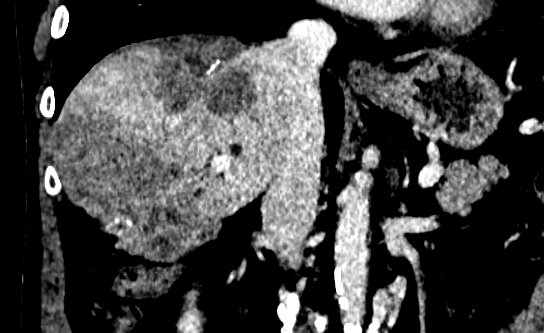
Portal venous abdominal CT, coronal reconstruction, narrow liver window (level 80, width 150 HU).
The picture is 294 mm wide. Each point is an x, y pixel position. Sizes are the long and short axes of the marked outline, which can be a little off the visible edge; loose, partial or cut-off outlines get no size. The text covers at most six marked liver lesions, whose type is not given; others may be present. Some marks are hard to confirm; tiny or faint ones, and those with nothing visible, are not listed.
FINDINGS: Three marked liver lesions are seen on this plane. (1) Hypoattenuating lesion, 10.4 x 5.3 cm, in the right lobe, abutting the liver capsule, at (156, 206). (2) 6.0 x 4.9 cm hypoattenuating lesion mostly in the right hepatic lobe, subcapsular, at (206, 70). (3) 0.5 cm hypoattenuating lesion in the right liver lobe, at (235, 149). Lesion 3 is too small to characterize. Lesion 1 is hypoattenuating to the liver parenchyma by about 25 HU (70 versus 95 HU). It shows heterogeneous contrast enhancement, from about 40 to 95 HU.
Impression: Multiple liver lesions in the right lobe, up to 10.4 cm here. All are hypoattenuating to the liver.